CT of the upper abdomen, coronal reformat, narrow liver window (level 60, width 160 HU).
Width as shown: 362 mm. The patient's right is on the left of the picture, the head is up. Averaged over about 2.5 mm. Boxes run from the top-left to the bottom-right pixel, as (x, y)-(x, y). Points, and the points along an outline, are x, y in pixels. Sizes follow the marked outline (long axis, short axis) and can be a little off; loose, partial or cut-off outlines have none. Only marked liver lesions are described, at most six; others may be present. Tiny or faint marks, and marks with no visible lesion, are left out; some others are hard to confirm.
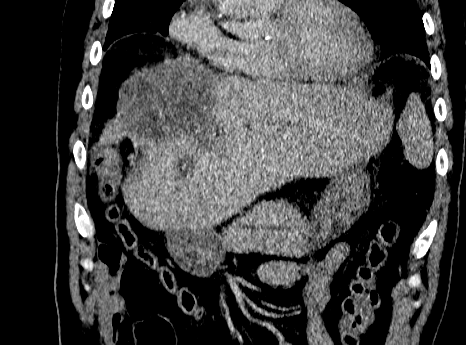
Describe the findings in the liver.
One marked liver lesion appears as two separate parts on this plane. (1a) Hypoattenuating part, 8.4 x 7.1 cm, in the liver, within (120, 59)-(222, 150). (1b) 1.8 x 1.3 cm ovoid hypoattenuating part in the liver, within (178, 156)-(193, 177).
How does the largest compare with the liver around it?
Part 1a measures about 45 HU against about 65 HU in the liver around it.